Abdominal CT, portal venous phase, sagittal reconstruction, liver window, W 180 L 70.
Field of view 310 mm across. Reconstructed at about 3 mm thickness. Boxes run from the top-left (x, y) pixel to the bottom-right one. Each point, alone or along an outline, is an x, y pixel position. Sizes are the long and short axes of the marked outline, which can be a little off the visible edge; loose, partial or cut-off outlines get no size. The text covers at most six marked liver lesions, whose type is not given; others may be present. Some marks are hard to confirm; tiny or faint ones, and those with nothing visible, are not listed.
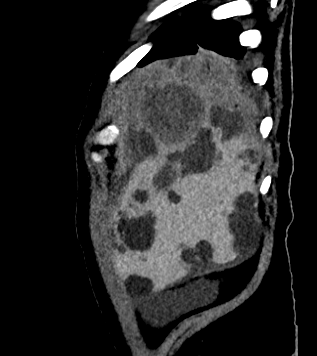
{"findings": "This plane shows at least 12 marked areas, which belong to at least five liver lesions. (1a) Large hypoattenuating part, in the right hepatic lobe, at (175, 115). (1b) Lobulated hypoattenuating part in the right lobe, subcapsular, 61 by 38 mm overall, within (227, 194) to (266, 255). (1c) Lobulated hypoattenuating part, 53 by 45 mm overall, in the right hepatic lobe, within (111, 211) to (155, 253). (1d) Hypoattenuating part, 36 by 31 mm, in the right liver lobe, posteriorly, within (211, 105) to (242, 140). (2) Hypoattenuating focal lesion, 29 by 25 mm, in the right hepatic lobe, within (124, 274) to (153, 299). (3) Lobulated hypoattenuating lesion in the right lobe, 32 by 21 mm overall, within (181, 242) to (212, 262).", "appearance": "Part 1a measures about 25 HU against about 65 HU in the liver around it. It could be a cluster of lesions or two adjacent lesions that have merged.", "impression": "Multiple liver lesions in the right lobe. All are hypoattenuating to the liver."}